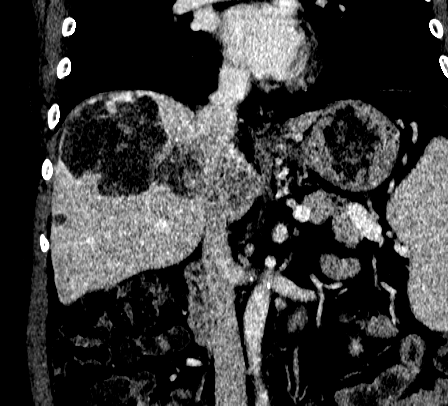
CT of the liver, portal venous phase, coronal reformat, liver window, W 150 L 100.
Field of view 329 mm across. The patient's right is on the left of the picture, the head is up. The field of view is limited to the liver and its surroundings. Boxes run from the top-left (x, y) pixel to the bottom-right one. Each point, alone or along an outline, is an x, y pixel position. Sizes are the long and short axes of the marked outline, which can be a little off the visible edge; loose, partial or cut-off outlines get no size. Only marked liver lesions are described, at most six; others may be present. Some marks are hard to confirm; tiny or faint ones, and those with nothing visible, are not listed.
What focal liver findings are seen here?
Two focal liver lesions are marked on this plane. (1) Large hypoattenuating lesion mainly in the right lobe, at (126, 149). (2) 10 by 8 mm round hypoattenuating, poorly enhancing focal lesion in the right lobe, within (54, 214) to (66, 224).
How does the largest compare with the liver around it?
Lesion 1 measures about 45 HU against about 115 HU in the liver around it. It enhances only in part. It could be a cluster of lesions or two adjacent lesions that have merged.